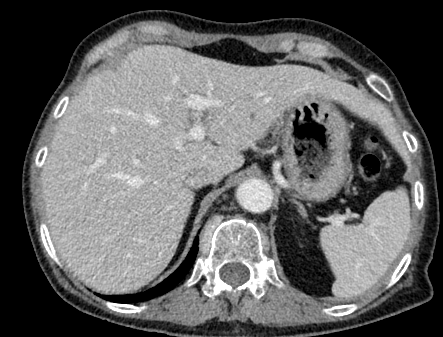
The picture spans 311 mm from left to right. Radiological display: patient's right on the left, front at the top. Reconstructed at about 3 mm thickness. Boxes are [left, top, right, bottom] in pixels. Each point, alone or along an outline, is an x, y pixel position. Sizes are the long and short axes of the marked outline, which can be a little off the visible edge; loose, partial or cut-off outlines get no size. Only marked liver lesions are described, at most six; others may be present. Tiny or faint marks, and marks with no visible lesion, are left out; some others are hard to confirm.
CT of the liver, portal venous phase, axial image, soft-tissue window, W 350 L 50.
Findings: This slice shows a hypoattenuating lesion in the left hepatic lobe, about 5 mm. It is too small to characterize. Its bounding box is [250, 113, 254, 119].
IMPRESSION: Hypoattenuating lesion in the left hepatic lobe, 5 mm on this slice.